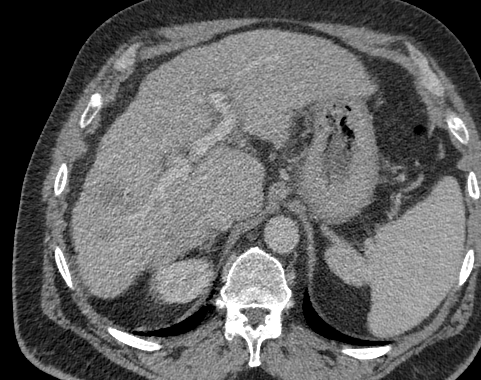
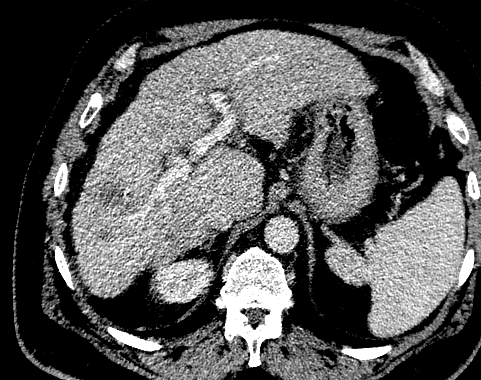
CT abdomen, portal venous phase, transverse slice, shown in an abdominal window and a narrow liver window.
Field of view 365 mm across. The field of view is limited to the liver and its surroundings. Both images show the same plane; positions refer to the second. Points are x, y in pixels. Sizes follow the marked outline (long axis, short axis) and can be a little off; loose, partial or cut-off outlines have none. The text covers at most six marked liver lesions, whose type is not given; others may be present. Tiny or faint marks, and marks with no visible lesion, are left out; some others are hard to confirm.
On this image: This slice shows a hypoattenuating lesion in the right liver lobe. It is hypoattenuating to the liver parenchyma by about 25 HU (45 versus 70 HU). Position: (110, 194).
Impression: Hypoattenuating lesion in the right liver lobe.